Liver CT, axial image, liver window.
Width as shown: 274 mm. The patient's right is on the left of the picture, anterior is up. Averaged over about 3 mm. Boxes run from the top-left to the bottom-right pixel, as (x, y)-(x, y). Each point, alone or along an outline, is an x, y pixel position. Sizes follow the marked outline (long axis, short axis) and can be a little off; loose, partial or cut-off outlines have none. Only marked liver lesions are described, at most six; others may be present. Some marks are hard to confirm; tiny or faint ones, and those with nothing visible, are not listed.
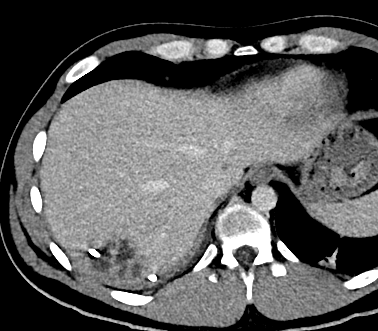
{"findings": "Rounded hypoattenuating lesion in the right liver lobe, posteriorly, about 3.7 x 3.4 cm.", "appearance": "It is hypoattenuating to the liver parenchyma by about 35 HU (40 versus 75 HU). Its attenuation is heterogeneous, from about 15 to 70 HU.", "position": "(91, 237)-(142, 282).", "impression": "Rounded hypoattenuating lesion in the right liver lobe, up to 3.7 cm here."}